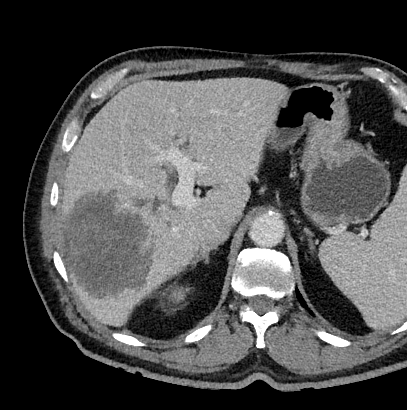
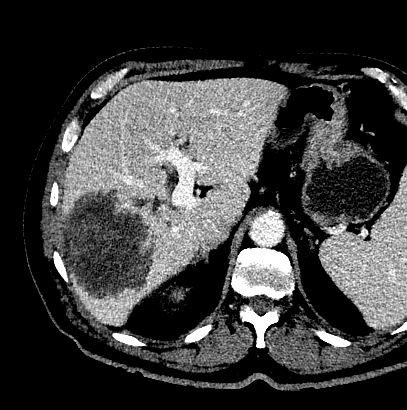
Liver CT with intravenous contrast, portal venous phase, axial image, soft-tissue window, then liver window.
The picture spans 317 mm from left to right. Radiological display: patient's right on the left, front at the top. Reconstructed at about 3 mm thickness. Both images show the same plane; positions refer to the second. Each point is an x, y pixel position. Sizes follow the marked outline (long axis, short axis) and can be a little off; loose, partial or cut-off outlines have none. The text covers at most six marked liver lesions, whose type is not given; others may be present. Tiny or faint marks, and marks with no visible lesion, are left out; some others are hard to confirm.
On this image: This slice shows a hypoattenuating lesion in the right lobe, about 86 by 70 mm. Its attenuation is about 30 HU; the adjacent liver is about 95 HU. It is well defined.
Conclusion: Hypoattenuating lesion, 8.6 cm, in the right lobe.